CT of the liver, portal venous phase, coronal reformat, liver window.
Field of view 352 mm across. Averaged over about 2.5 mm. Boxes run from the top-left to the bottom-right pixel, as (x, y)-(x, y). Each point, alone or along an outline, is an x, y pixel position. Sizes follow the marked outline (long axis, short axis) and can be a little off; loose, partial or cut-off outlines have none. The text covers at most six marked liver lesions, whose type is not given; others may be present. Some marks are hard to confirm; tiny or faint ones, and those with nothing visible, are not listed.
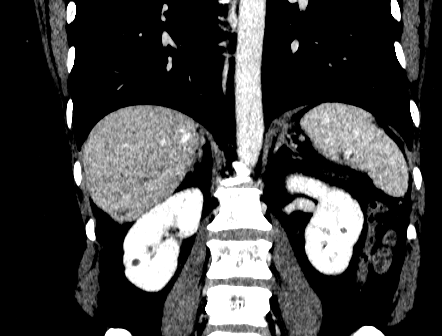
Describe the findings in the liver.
There is a hypoattenuating focal lesion in the right liver lobe, measuring about 9 by 6 mm. At this size it is too small to characterize.
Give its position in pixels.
It lies within (117, 210)-(127, 216).